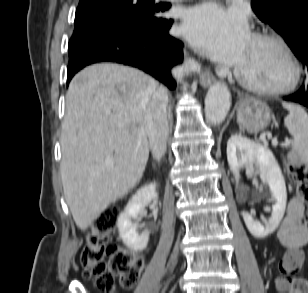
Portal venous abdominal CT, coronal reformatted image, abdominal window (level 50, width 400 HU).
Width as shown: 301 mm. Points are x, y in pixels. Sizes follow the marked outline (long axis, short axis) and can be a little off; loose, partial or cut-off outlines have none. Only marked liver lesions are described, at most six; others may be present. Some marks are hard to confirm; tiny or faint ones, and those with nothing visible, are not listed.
FINDINGS: Four marked liver lesions are seen on this plane. (1) Round hypoattenuating lesion, 19 by 18 mm, in the right lobe, at (122, 90). (2) Hypoattenuating focal lesion, 12 by 10 mm, in the right liver lobe, at (80, 80). (3) Hypoattenuating focal lesion in the right liver lobe, at (132, 127). (4) Hypoattenuating focal lesion in the right lobe, at (76, 131). Lesion 1's attenuation is about 80 HU; the adjacent liver is about 110 HU.
Conclusion: Multiple liver lesions in the right lobe. All are hypoattenuating to the liver.